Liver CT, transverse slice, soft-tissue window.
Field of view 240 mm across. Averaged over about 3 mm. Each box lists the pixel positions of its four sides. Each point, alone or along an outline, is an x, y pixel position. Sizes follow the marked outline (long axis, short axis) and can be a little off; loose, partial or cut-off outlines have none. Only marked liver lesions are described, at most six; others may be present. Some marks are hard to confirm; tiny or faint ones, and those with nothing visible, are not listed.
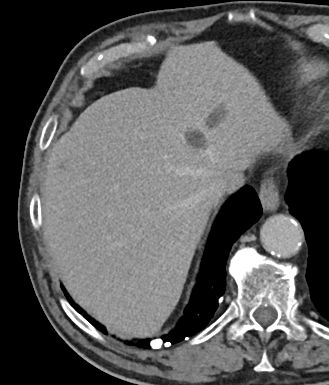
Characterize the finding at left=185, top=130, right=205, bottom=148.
Ovoid hypoattenuating lesion in the liver, about 18 by 13 mm. It measures about 15 HU against about 90 HU in the liver around it. It is well defined.
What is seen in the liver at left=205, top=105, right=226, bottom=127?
Hypoattenuating focal lesion in the left hepatic lobe, about 19 by 12 mm. It is hypoattenuating to the liver parenchyma by about 60 HU (25 versus 85 HU). It is well defined.
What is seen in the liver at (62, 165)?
Hypoattenuating focal lesion in the right liver lobe. This slice passes near its upper end.